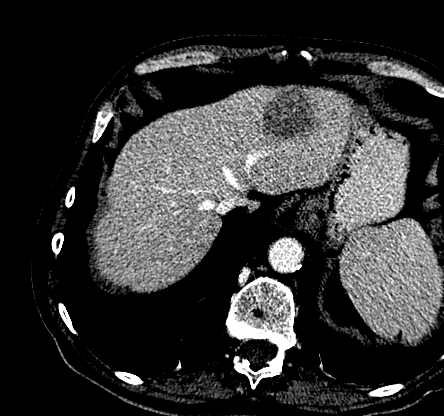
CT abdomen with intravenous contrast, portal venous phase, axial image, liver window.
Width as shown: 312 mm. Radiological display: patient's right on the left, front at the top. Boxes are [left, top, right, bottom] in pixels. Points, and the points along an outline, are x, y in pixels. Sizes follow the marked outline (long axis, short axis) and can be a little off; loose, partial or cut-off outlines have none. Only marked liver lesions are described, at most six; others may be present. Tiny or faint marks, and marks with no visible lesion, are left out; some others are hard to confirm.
This slice shows a round hypoattenuating mass lesion in the left lobe, about 40 x 36 mm. It measures about 70 HU against about 110 HU in the liver around it. Outline: 287,89 296,89 306,96 315,109 318,124 309,134 305,136 292,139 279,139 271,136 265,131 263,116 266,105 279,92.